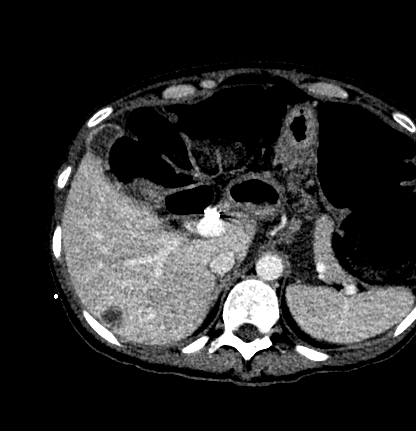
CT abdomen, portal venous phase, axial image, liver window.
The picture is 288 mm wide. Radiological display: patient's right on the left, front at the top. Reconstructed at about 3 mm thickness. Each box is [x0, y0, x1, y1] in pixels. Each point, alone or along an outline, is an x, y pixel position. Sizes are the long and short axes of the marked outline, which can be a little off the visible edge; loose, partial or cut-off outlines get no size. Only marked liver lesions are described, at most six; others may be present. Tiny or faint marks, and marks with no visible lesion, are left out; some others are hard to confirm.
A hypoattenuating, poorly enhancing lesion is seen in the right hepatic lobe, toward the back; it measures about 15 by 15 mm on this slice. It is hypoattenuating to the liver parenchyma by about 75 HU (55 versus 130 HU). Position: [101, 307, 122, 327].